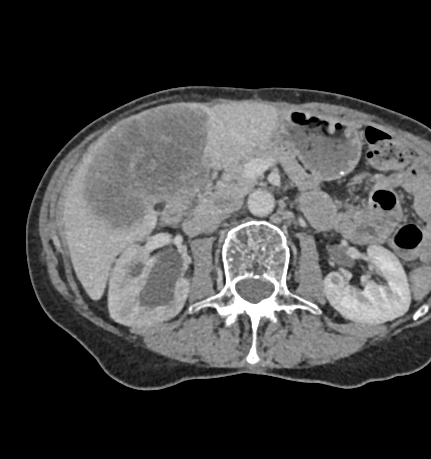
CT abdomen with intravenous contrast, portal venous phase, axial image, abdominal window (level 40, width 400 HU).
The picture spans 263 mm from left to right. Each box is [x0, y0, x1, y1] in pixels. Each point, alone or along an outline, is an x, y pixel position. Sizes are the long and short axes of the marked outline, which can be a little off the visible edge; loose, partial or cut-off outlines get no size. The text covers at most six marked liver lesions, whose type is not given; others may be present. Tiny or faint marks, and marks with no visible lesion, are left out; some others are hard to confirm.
FINDINGS: There is a poorly enhancing, hypoattenuating mass lesion mostly in the right hepatic lobe, measuring about 92 x 63 mm. It measures about 40 HU against about 100 HU in the liver around it. Its outline runs through 173,107 195,108 206,114 204,155 210,163 212,174 201,174 200,188 190,200 172,203 162,198 161,202 156,202 147,210 137,224 123,228 109,226 92,212 84,196 84,179 94,154 122,123.
Summary: Poorly enhancing, hypoattenuating mass lesion mostly in the right hepatic lobe, 9.2 cm on this slice.